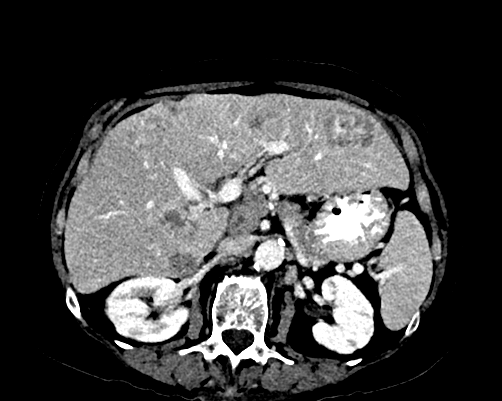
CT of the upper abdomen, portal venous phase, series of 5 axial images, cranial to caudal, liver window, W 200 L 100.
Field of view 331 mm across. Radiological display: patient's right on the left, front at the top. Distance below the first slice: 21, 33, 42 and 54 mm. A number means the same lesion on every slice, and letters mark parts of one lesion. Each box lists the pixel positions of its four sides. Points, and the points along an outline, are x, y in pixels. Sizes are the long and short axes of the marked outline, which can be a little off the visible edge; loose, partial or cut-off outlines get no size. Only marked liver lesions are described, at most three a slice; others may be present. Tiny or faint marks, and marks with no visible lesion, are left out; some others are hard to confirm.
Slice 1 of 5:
There are five marked areas on this slice; they are parts of four liver lesions. (1) 3.6 x 2.8 cm mildly hypoattenuating mass in the left hepatic lobe, within left=324, top=106, right=373, bottom=147. (2a) Hypoattenuating part, in the liver, at (175, 220). This slice passes near its upper end. (2b) Hypoattenuating part in the liver, at (183, 264). This slice passes near its upper end. Lesion 1 measures about 115 HU against about 130 HU in the liver around it. It shows heterogeneous contrast enhancement, from about 85 to 155 HU.
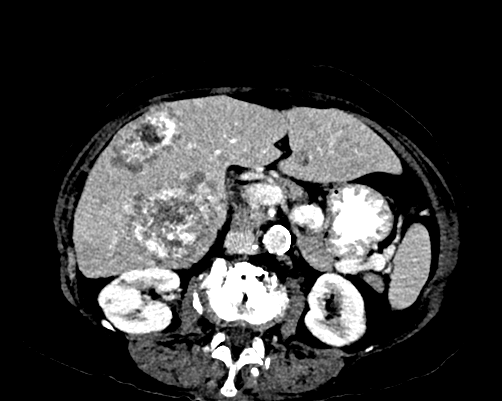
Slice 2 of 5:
This slice shows three marked areas, which belong to two liver lesions. (2a) 6.6 x 5.9 cm heterogeneously enhancing part in the liver, abutting the liver capsule, within left=129, top=173, right=224, bottom=267. (2b) 5.0 x 2.8 cm oval part with heterogeneous enhancement in the liver, within left=111, top=108, right=175, bottom=172. (3) 1.1 x 1.0 cm hypoattenuating focal lesion in the left hepatic lobe, within left=294, top=151, right=308, bottom=165. Part 2a's values run from about 75 to 180 HU.
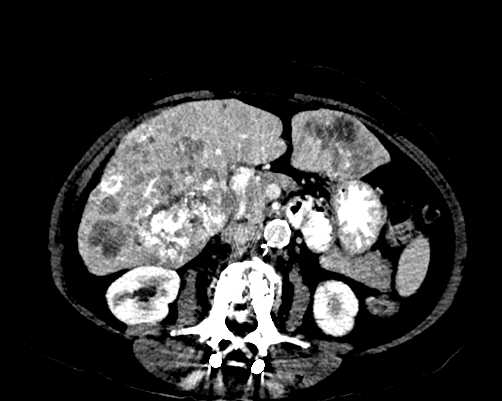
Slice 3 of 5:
There are three marked areas on this slice; they are parts of two liver lesions. (2a) Large part with heterogeneous enhancement, mainly in the right lobe, at (172, 216). (4) 5.2 x 3.1 cm hypoattenuating lesion in the left hepatic lobe, within left=304, top=116, right=374, bottom=175. (2b) Almost isoattenuating part, 2.7 x 1.4 cm, in the right liver lobe, within left=99, top=174, right=120, bottom=214. Part 2a could be a cluster of lesions or two adjacent lesions that have merged.
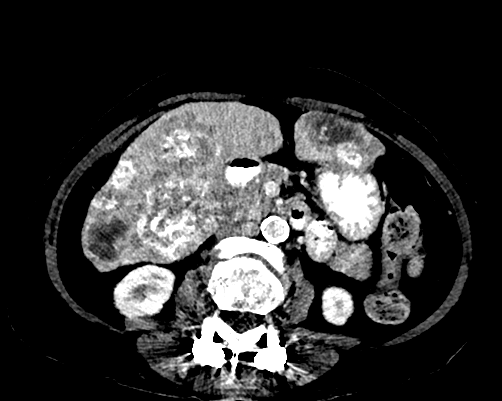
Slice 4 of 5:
Two focal liver lesions are marked on this slice. (2) Large lesion with heterogeneous contrast enhancement mostly in the right hepatic lobe, abutting the liver capsule, at (162, 197). (4) Heterogeneously enhancing lesion, 5.2 x 2.9 cm, in the left hepatic lobe, within left=304, top=116, right=377, bottom=169. Lesion 2 ranges from about 55 to 200 HU.
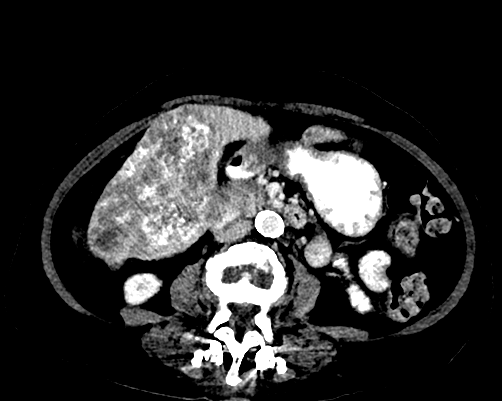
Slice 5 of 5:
(2) A mass lesion with heterogeneous enhancement is seen mostly in the right hepatic lobe, subcapsular; it measures about 11.5 x 7.1 cm on this slice. It ranges from about 75 to 185 HU. It lies within left=93, top=106, right=229, bottom=252.
IMPRESSION: These slices show six marked liver lesions in both lobes.